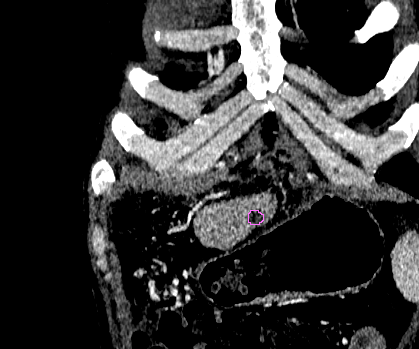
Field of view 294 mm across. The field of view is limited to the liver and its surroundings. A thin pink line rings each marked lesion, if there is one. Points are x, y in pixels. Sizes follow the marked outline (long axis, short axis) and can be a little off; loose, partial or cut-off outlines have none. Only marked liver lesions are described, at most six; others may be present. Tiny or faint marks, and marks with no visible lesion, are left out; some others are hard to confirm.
Abdominal CT with intravenous contrast, portal venous phase, coronal reformat, liver window.
Findings: This plane shows a round hypoattenuating focal lesion in the left liver lobe, about 10 by 10 mm. It is hypoattenuating to the liver parenchyma by about 70 HU (25 versus 95 HU).
Summary: Round hypoattenuating focal lesion, 1.0 cm, in the left liver lobe.